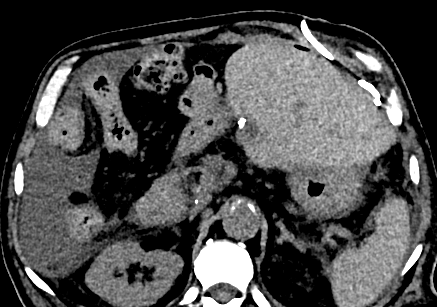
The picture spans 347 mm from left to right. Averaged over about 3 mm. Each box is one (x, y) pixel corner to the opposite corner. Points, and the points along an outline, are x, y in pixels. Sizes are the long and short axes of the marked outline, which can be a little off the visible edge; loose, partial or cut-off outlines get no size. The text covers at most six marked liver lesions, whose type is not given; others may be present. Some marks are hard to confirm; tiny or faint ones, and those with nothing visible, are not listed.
CT of the liver, axial image, narrow liver window (level 40, width 160 HU).
Ovoid focal lesion in the left liver lobe, about 1.4 x 1.0 cm. Outline: 251,123 253,123 256,126 257,132 254,137 248,139 244,132 247,126.